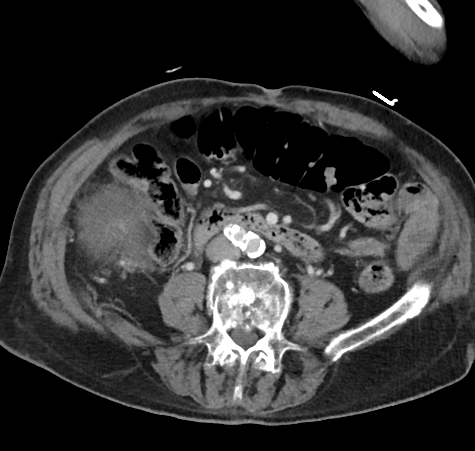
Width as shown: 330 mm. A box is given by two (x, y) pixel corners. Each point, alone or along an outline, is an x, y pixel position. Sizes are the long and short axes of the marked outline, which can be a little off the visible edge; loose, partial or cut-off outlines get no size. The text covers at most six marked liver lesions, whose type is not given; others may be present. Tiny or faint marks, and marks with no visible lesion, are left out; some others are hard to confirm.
CT of the upper abdomen with intravenous contrast, portal venous phase, transverse slice, soft-tissue window, W 400 L 50.
Mass lesion in the right lobe, subcapsular. This slice passes near its lower end. Location on the image: (112, 219).